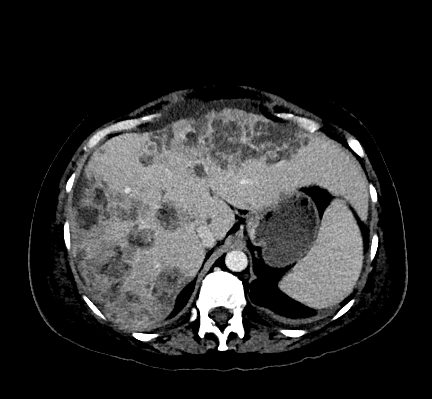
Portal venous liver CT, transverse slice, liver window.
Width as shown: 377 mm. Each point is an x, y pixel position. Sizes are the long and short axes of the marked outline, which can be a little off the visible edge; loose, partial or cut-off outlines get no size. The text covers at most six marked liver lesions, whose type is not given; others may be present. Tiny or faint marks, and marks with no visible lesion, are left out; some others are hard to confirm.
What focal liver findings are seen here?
This slice shows at least nine marked areas, which belong to at least three liver lesions. (1a) 110 by 53 mm hypoattenuating, poorly enhancing part in the left hepatic lobe, at (227, 142). (1b) Large hypoattenuating part, in the right liver lobe, at (103, 275). (1c) Large lobulated hypoattenuating part in the right hepatic lobe, at (90, 203). (2) 42 by 28 mm hypoattenuating lesion mainly in the right lobe, subcapsular, at (170, 282). (1d) Hypoattenuating part, in the liver, at (162, 133). (1e) Poorly enhancing, hypoattenuating part in the liver, at (169, 217).
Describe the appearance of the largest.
Part 1a is hypoattenuating to the liver parenchyma by about 40 HU (50 versus 90 HU).